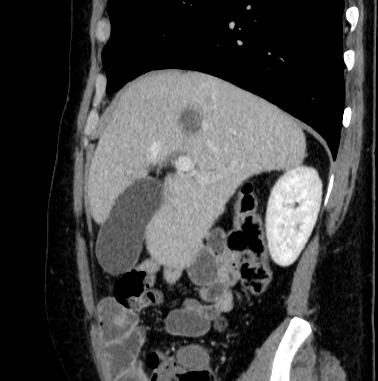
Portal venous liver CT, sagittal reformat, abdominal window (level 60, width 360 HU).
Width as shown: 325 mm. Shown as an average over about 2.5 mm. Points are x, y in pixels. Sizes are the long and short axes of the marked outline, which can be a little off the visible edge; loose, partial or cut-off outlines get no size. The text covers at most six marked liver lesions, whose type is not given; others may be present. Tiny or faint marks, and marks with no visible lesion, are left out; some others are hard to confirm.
Findings: There is a round poorly enhancing, hypoattenuating focal lesion in the right lobe, measuring about 24 by 20 mm. Its attenuation is about 40 HU; the adjacent liver is about 110 HU.
Impression: Round poorly enhancing, hypoattenuating focal lesion, 2.4 cm, in the right lobe.